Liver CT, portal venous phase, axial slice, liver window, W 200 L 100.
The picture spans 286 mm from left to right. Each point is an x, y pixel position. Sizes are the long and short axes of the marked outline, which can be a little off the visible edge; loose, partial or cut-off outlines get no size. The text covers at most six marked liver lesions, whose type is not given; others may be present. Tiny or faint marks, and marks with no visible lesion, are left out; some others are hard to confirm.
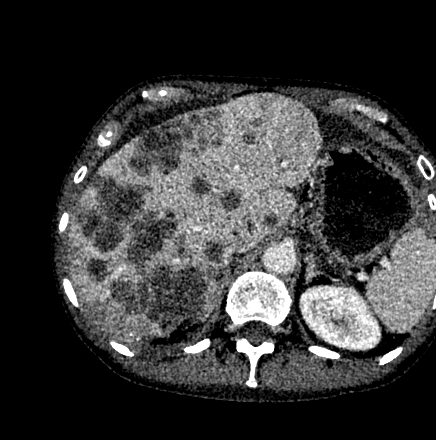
Description: This slice shows eight marked areas, which belong to five liver lesions. (1a) Large hypoattenuating part, mainly in the right lobe, at (166, 296). (1b) Large hypoattenuating part, in the right lobe, at (116, 216). (1c) Large hypoattenuating part, in the liver, at (160, 146). (1d) Lobulated hypoattenuating part, in the liver, at (229, 200). (2) 16 x 14 mm hypoattenuating focal lesion in the right lobe, at (97, 269). (3) 10 x 9 mm poorly enhancing, hypoattenuating focal lesion in the liver, at (271, 220). Part 1a's attenuation is about 60 HU; the adjacent liver is about 110 HU. It enhances only in part, measuring from about 30 to 105 HU. It could be a cluster of lesions or two adjacent lesions that have merged.
IMPRESSION: Multiple liver lesions in both lobes. All are hypoattenuating to the liver.